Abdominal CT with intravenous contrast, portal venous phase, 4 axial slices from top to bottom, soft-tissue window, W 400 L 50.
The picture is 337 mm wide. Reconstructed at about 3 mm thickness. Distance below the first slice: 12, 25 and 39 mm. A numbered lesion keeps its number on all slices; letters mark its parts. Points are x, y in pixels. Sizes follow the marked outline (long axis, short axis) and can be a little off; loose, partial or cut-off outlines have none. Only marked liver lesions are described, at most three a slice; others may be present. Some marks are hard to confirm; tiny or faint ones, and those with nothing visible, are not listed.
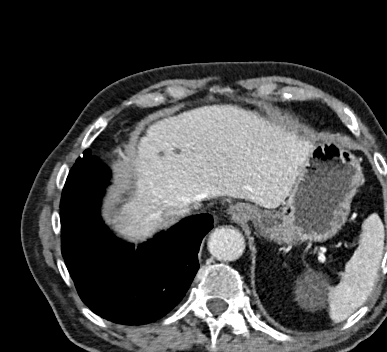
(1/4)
Three marked liver lesions are seen on this slice. (1) Hypoattenuating focal lesion, in the liver, at (127, 217). It is larger on the slices below. (2) 0.6 cm hypoattenuating lesion in the liver, at (177, 151). (3) Hypoattenuating lesion, in the liver, at (161, 153). This slice passes near its upper end. At this size, lesion 2 is too small to characterize. Lesion 1 measures about 100 HU against about 125 HU in the liver around it.
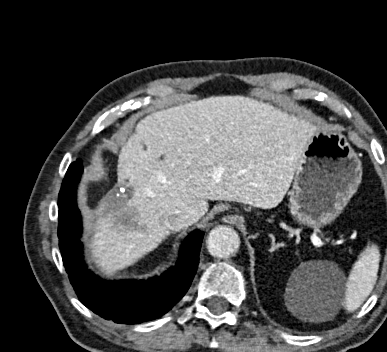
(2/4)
Three marked liver lesions are seen on this slice. (1) Hypoattenuating lesion, in the liver, at (129, 218). (3) Hypoattenuating lesion, in the liver, at (161, 157). This slice passes near its lower end. (4) 0.4 cm hypoattenuating focal lesion in the liver, at (144, 147). At this size, lesion 4 is too small to characterize. Lesion 1 is hypoattenuating to the liver parenchyma by about 60 HU (75 versus 135 HU).
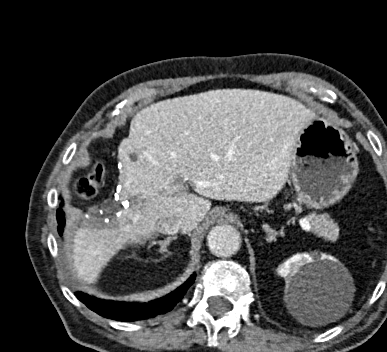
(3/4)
(5) Hypoattenuating focal lesion in the liver, about 0.8 cm. It is too small to characterize. Position: (133, 157).
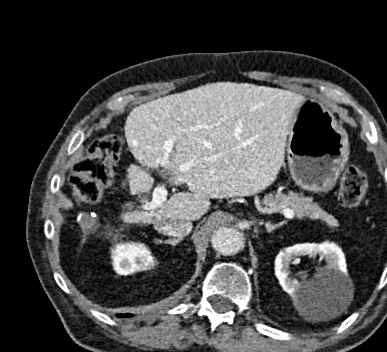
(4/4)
No focal liver lesion is marked on this slice. The liver measures about 140 HU.
Conclusion: Five marked liver lesions are seen on these slices.